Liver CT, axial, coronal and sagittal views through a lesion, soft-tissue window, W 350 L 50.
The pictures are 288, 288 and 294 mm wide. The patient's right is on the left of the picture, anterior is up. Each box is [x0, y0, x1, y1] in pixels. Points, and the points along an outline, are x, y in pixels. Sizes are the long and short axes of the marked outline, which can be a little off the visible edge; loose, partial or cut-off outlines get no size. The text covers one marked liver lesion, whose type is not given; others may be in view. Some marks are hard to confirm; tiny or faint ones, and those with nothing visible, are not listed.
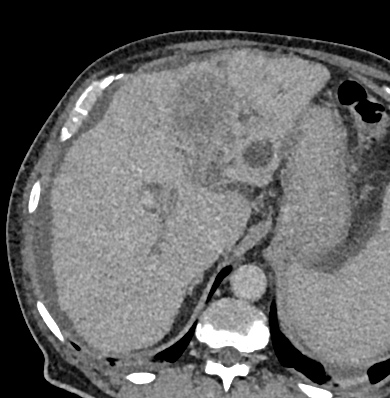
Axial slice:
There is a large hypoattenuating lesion in the left liver lobe. Its attenuation is about 55 HU; the adjacent liver is about 80 HU. Position: (205, 109).
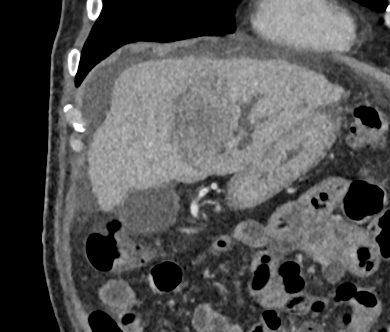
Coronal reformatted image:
7.9 x 5.2 cm. Location on the image: [169, 65, 239, 171].
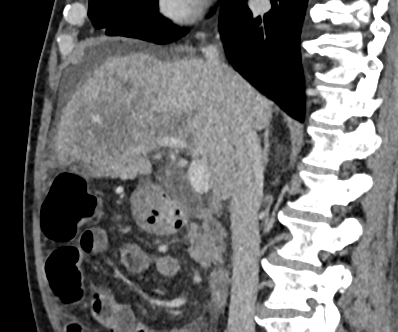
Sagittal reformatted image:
Location on the image: (108, 132).
IMPRESSION: Large hypoattenuating lesion in the left liver lobe.